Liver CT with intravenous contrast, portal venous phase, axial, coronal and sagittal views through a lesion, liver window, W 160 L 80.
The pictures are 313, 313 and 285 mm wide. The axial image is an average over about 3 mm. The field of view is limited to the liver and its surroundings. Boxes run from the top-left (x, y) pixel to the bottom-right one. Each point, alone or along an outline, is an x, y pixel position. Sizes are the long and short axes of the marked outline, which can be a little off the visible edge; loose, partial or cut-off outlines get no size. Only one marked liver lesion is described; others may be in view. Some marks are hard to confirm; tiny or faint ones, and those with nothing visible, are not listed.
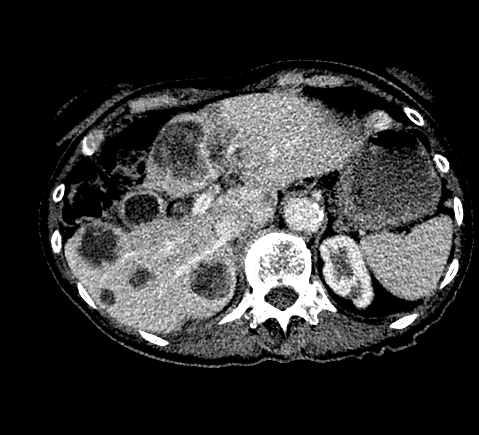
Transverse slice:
There is a round poorly enhancing, hypoattenuating focal lesion mostly in the right hepatic lobe, measuring about 2.8 x 2.6 cm. It measures about 45 HU against about 105 HU in the liver around it. Its outline runs through 212,261 223,263 230,276 229,290 227,294 220,298 207,298 199,295 193,291 190,286 190,276 192,271 200,263.
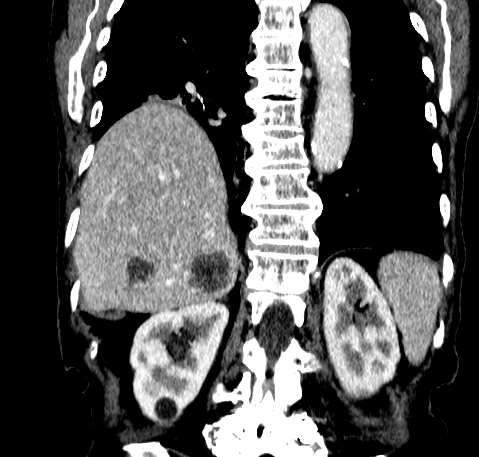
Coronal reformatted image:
3.0 x 2.8 cm. Its outline runs through 211,252 222,252 225,255 229,263 230,280 225,288 220,291 213,292 212,294 208,294 207,292 203,292 190,285 189,278 194,258 201,254 210,254.
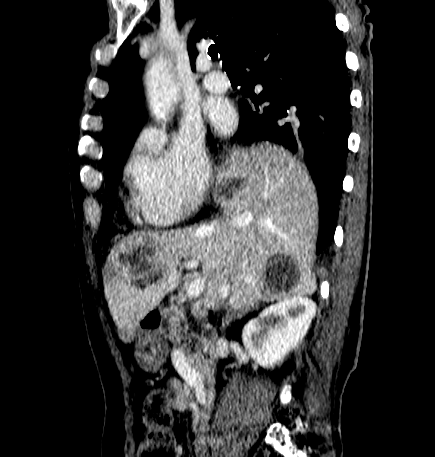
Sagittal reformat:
2.8 x 2.6 cm. Its outline runs through 276,252 283,252 284,254 291,255 298,266 299,276 296,285 291,291 284,292 283,294 277,294 276,292 271,292 266,289 261,279 265,261 270,255 275,254.
Conclusion: The lesion is 2.7 x 2.6 x 2.9 cm in extent (transverse x anteroposterior x craniocaudal), about 11 mL.